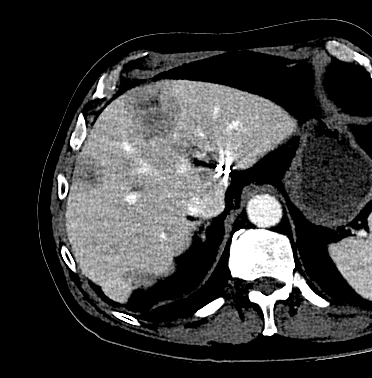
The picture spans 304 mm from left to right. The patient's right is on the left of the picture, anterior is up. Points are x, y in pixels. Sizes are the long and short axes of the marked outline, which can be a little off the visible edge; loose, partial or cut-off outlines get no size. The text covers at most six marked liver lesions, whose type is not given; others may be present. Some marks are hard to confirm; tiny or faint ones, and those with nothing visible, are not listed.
CT of the upper abdomen, portal venous phase, axial slice, liver window, W 180 L 90.
FINDINGS: At least three marked liver lesions are seen on this slice. (1) Rounded hypoattenuating lesion, 47 x 45 mm, mostly in the right hepatic lobe, at (154, 112). (2) 28 x 25 mm rounded hypoattenuating lesion in the right liver lobe, at (89, 174). (3) Hypoattenuating lesion, 25 x 13 mm, in the right liver lobe, toward the back, at (135, 277). Lesion 1 measures about 85 HU against about 110 HU in the liver around it.
Impression: Multiple liver lesions in the right lobe, up to 4.7 cm here. All are hypoattenuating to the liver.